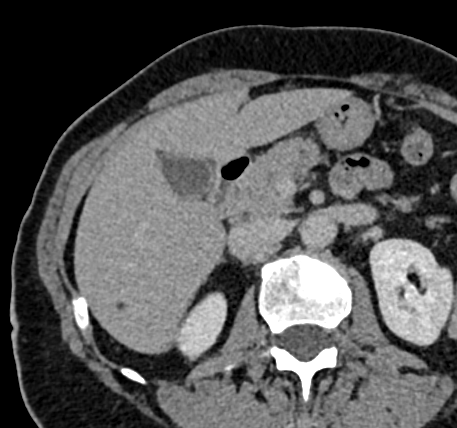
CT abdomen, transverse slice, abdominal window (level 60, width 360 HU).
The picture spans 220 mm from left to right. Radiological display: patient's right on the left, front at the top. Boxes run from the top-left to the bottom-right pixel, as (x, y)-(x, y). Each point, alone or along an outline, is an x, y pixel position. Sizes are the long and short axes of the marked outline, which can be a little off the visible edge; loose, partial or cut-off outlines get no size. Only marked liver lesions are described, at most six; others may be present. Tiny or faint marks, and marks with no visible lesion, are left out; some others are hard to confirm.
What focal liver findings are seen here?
Hypoattenuating lesion in the right lobe, posteriorly, about 0.6 cm. At this size it is too small to characterize.
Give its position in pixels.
It lies within (115, 301)-(126, 311).